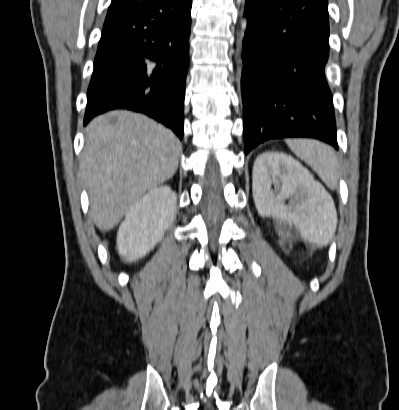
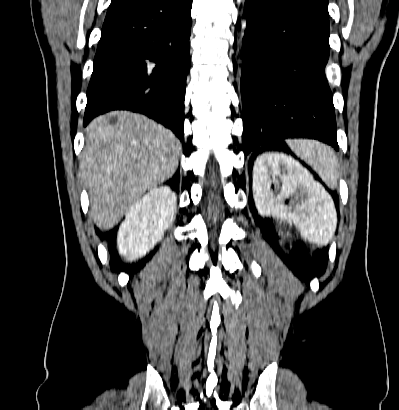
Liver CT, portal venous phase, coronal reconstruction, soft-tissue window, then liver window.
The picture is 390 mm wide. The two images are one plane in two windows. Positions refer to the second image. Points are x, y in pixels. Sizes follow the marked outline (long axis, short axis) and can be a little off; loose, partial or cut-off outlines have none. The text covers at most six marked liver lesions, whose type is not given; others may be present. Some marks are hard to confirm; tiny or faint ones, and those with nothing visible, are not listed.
FINDINGS: A rounded hypoattenuating focal lesion is seen in the right lobe; it measures about 11 by 10 mm on this plane. Its attenuation is about 35 HU; the adjacent liver is about 75 HU. It lies at (112, 120).
Conclusion: Rounded hypoattenuating focal lesion in the right lobe, up to 1.1 cm here.